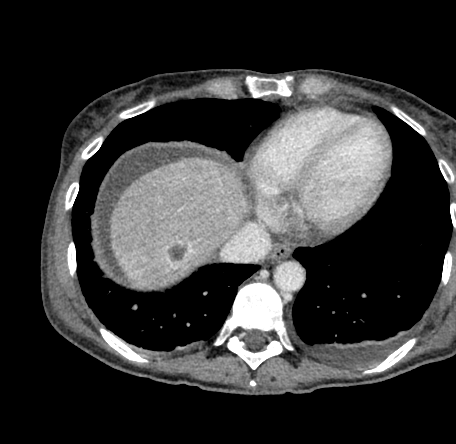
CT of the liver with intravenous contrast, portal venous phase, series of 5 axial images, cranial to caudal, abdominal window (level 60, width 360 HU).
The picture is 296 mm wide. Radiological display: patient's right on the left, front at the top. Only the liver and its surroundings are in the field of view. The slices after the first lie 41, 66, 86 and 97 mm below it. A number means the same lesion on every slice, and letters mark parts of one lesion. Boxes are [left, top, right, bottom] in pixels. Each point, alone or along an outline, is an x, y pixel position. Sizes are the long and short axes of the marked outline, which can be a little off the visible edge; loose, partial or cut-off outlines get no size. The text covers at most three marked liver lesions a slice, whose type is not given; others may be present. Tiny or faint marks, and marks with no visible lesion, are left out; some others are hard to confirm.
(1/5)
(1) There is a round hypoattenuating focal lesion in the right liver lobe, measuring about 11 x 10 mm. Its attenuation is about 30 HU; the adjacent liver is about 120 HU. It is well circumscribed. Location on the image: [169, 245, 185, 259].
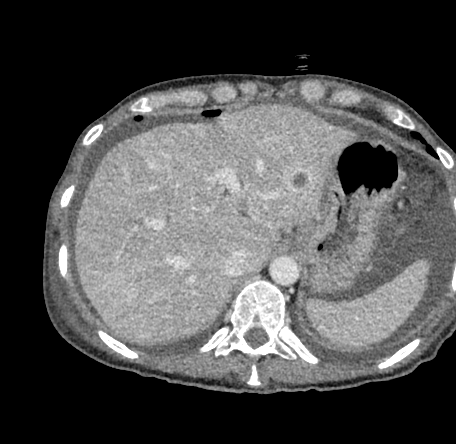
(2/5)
(2) Poorly enhancing, hypoattenuating focal lesion in the left liver lobe, about 10 x 9 mm. It is hypoattenuating to the liver parenchyma by about 80 HU (45 versus 125 HU). It is well circumscribed. Its bounding box is [292, 173, 306, 186].
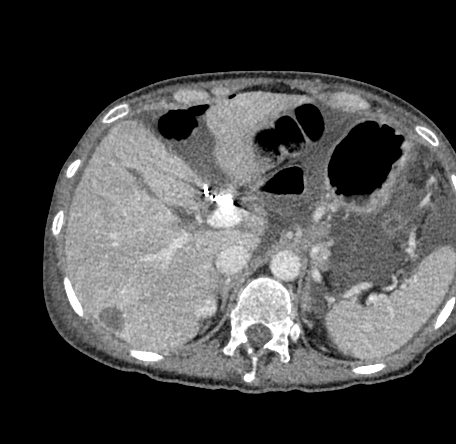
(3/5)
(3) Hypoattenuating, poorly enhancing lesion in the right lobe, posteriorly, about 17 x 14 mm. Its attenuation is about 45 HU; the adjacent liver is about 120 HU. It is well circumscribed. It lies within [99, 307, 123, 329].
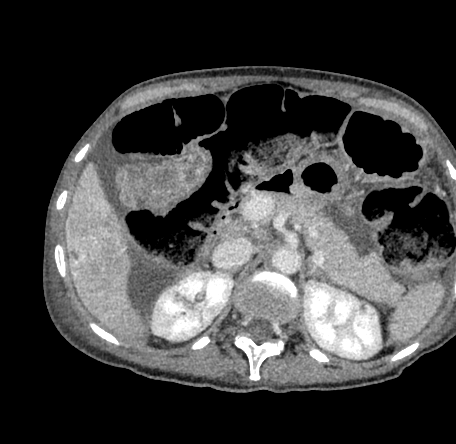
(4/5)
(4) A hypoattenuating focal lesion is seen in the right lobe; it measures about 5 mm on this slice. At this size it is too small to characterize. Location on the image: [72, 251, 77, 258].
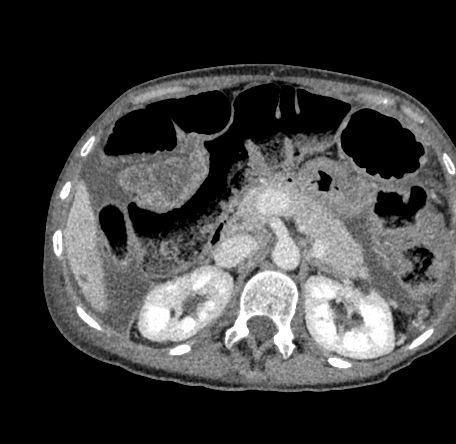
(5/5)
(5) A hypoattenuating lesion is seen in the right lobe, toward the back; it measures about 7 mm on this slice. At this size it is too small to characterize. Position: [79, 275, 88, 283].
Impression: Five marked liver lesions are seen on these slices in both lobes. The largest spans 16 mm transverse, 15 mm anteroposterior and 16 mm craniocaudal, volume about 1.9 mL.